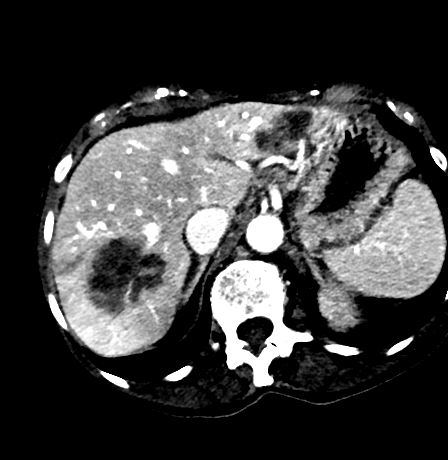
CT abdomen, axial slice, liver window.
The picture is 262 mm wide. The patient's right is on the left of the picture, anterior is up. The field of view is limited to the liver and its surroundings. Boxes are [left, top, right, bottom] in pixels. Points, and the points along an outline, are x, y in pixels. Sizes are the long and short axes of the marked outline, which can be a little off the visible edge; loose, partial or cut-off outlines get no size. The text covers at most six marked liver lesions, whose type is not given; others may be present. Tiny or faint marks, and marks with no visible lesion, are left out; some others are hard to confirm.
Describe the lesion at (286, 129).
Oval hypoattenuating lesion in the left hepatic lobe, about 3.7 x 2.0 cm. It is hypoattenuating to the liver parenchyma by about 70 HU (70 versus 140 HU). Its attenuation is heterogeneous, from about 40 to 110 HU. It is well circumscribed.
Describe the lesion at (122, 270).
Hypoattenuating mass lesion in the right hepatic lobe, about 5.0 x 4.0 cm. Its attenuation is about 60 HU; the adjacent liver is about 140 HU. It is heterogeneous, ranging from about 40 to 100 HU.